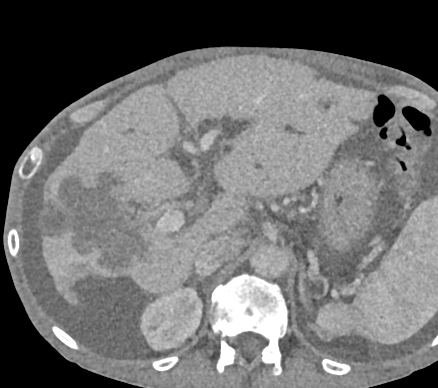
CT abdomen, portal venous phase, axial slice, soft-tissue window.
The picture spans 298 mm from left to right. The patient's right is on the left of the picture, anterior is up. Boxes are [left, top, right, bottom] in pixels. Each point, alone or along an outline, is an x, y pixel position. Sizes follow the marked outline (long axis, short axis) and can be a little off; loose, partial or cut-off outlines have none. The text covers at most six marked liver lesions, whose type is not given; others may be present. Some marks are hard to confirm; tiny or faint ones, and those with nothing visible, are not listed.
- Findings: A poorly enhancing, hypoattenuating mass lesion is seen in the right hepatic lobe; it measures about 80 x 61 mm on this slice.
- Appearance: It is hypoattenuating to the liver parenchyma by about 50 HU (45 versus 95 HU).
- Position: It lies within [38, 171, 149, 271].
- Impression: Poorly enhancing, hypoattenuating mass lesion in the right hepatic lobe, up to 8.0 cm here.